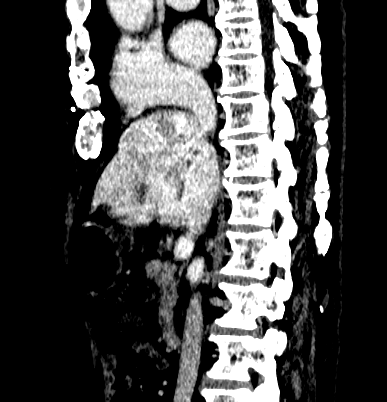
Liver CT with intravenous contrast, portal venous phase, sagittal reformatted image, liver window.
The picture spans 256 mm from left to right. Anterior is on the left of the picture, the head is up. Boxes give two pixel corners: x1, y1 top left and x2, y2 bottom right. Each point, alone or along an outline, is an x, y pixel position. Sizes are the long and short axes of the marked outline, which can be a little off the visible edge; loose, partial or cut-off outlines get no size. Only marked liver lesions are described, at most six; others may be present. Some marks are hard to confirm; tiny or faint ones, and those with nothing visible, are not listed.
This plane shows a large slightly hyperattenuating mass lesion in the liver. It is hyperattenuating to the liver parenchyma by about 15 HU (150 versus 135 HU). It shows heterogeneous contrast enhancement, from about 115 to 180 HU. It lies at (160, 157).